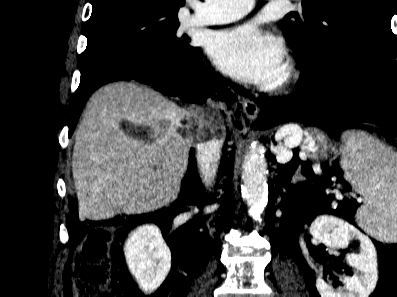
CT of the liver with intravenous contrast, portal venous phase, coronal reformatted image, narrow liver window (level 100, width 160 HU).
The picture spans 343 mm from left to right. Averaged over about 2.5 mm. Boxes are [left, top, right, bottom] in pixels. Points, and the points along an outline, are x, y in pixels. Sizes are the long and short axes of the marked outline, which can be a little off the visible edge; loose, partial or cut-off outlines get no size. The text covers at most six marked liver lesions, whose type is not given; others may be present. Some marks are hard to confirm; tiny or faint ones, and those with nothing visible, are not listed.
This plane shows three marked areas that join into one lesion outside it. (1a) Hypoattenuating part, 42 x 29 mm, in the liver, within [177, 107, 225, 140]. (1b) Lobulated poorly enhancing, hypoattenuating part, 36 x 12 mm overall, in the right lobe, outline 123,120 125,120 126,122 134,126 146,127 149,131 153,133 160,132 160,133 158,136 155,136 151,140 143,140 132,137 121,128 120,123. (1c) Hypoattenuating part, in the right liver lobe, at (163, 127). Part 1a's attenuation is about 70 HU; the adjacent liver is about 115 HU.